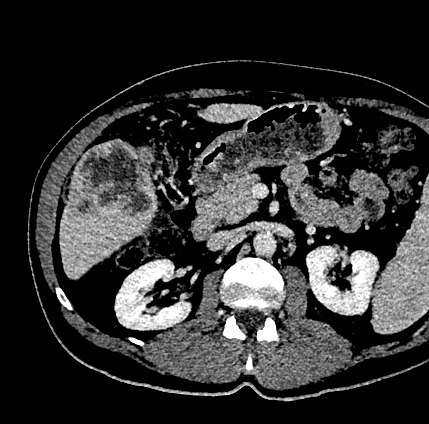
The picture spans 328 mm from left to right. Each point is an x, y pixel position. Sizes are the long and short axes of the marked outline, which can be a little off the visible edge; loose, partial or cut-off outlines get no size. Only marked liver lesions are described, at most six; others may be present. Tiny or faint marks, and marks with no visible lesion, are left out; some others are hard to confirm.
CT of the upper abdomen, portal venous phase, axial slice, liver window.
{"findings": "Large hypoattenuating mass in the right liver lobe. It is larger on the slices above.", "appearance": "Its attenuation is about 40 HU; the adjacent liver is about 85 HU. It is partially enhancing, ranging from about 15 to 80 HU. It could be a cluster of lesions or two adjacent lesions that have merged.", "position": "(112, 175).", "impression": "Large hypoattenuating mass in the right liver lobe on this slice."}